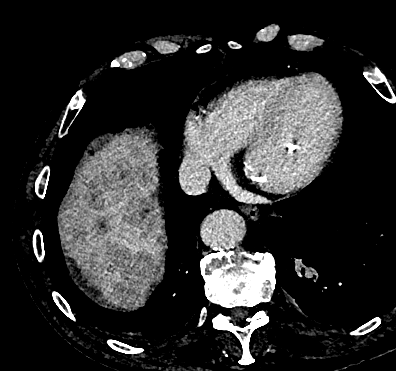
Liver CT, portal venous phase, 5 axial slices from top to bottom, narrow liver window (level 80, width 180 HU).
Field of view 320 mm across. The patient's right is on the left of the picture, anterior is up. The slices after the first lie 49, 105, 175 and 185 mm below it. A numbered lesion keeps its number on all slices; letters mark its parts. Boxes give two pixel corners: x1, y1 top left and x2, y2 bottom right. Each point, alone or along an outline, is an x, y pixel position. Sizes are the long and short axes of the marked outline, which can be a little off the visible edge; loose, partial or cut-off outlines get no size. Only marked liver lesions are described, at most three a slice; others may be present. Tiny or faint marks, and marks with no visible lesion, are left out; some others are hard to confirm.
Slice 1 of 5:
There are six marked areas on this slice; they are parts of three liver lesions. (1a) Lobulated hypoattenuating part, in the right liver lobe, posteriorly, at (142, 264). It is larger on the slices below. (1b) Hypoattenuating part, in the right hepatic lobe, at (144, 209). This slice passes near its upper end. (1c) Slightly hypoattenuating part in the right hepatic lobe, at (95, 198). It is larger on the slices below. Part 1a's attenuation is about 70 HU; the adjacent liver is about 90 HU. It could be a cluster of lesions or two adjacent lesions that have merged.
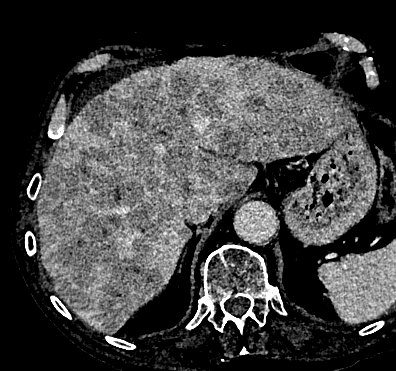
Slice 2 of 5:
This slice shows at least three marked areas that join into one lesion outside it. (1a) Large hypoattenuating part in the liver, at (153, 111). (1b) Large hypoattenuating part in the right lobe, at (84, 257). (1c) Hypoattenuating part in the right liver lobe, at (71, 148). Part 1a measures about 70 HU against about 90 HU in the liver around it. It may consist of adjoining lesions.
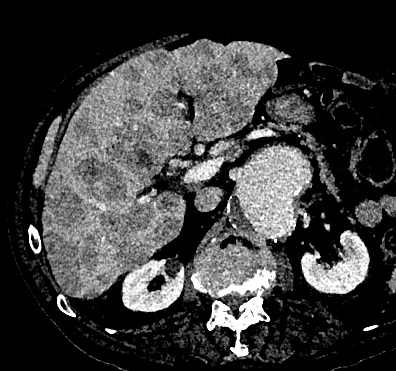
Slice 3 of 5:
There are at least 11 marked areas on this slice; they are parts of at least two liver lesions. (1a) Large hypoattenuating part mainly in the right lobe, at (101, 179). (1b) Large lobulated slightly hypoattenuating part, in the left lobe, at (223, 100). (1c) Large hypoattenuating part in the right liver lobe, at (164, 216). Part 1a is hypoattenuating to the liver parenchyma by about 25 HU (70 versus 95 HU). It could be a cluster of lesions or two adjacent lesions that have merged.
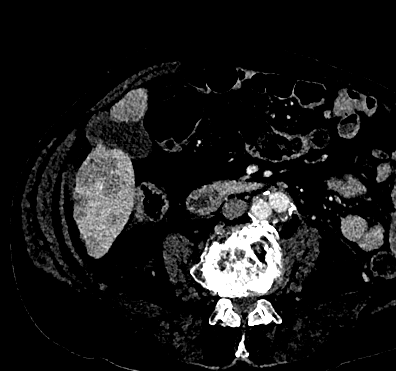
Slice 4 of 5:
There are five marked areas on this slice; they are parts of three liver lesions. (1a) Lobulated hypoattenuating part, in the right hepatic lobe, at (101, 167). It is larger on the slices above. (1b) Hypoattenuating part, in the liver, at (128, 109). This slice passes near its lower end. (1c) Hypoattenuating part, in the right hepatic lobe, subcapsular, at (93, 246). This slice passes near its lower end. Part 1a's attenuation is about 75 HU; the adjacent liver is about 95 HU. Its outline is notched, as when neighboring lesions touch.
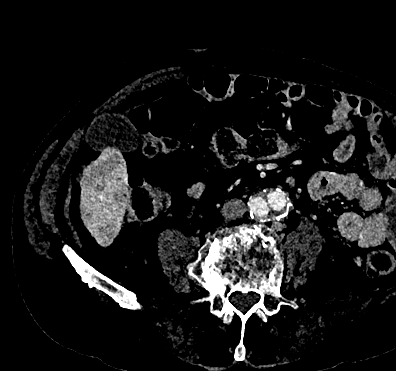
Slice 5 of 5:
This slice shows three marked areas, which belong to two liver lesions. (1a) Hypoattenuating part in the right hepatic lobe, subcapsular, at (96, 175). It is larger on the slices above. (2) Hypoattenuating lesion, in the right lobe, subcapsular, at (106, 234). (1b) Hypoattenuating part, in the right lobe, at (120, 196). It is larger on the slices above. Part 1a measures about 75 HU against about 100 HU in the liver around it.
IMPRESSION: Marked liver lesions in both lobes; areas that are separate on one slice join above or below it.